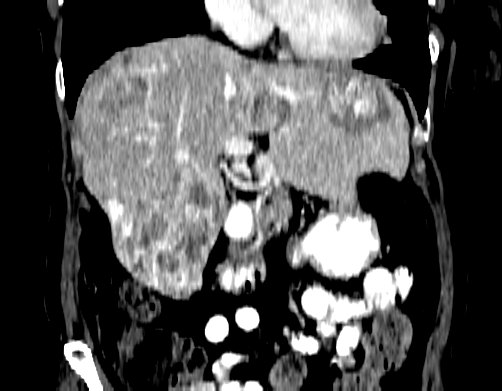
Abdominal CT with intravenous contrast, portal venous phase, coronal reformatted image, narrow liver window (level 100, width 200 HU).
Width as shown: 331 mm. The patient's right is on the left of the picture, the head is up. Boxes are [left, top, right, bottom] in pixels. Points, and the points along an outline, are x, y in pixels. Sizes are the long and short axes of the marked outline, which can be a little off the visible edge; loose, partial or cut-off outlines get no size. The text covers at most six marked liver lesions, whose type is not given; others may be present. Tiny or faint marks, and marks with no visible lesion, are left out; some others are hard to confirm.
{"findings": "There are at least six marked areas on this plane; they are parts of at least four liver lesions. (1) Lobulated heterogeneously enhancing lesion, 8.3 x 7.8 cm overall, in the liver, subcapsular, outline 194,182 217,195 220,213 213,223 196,290 186,290 183,299 168,299 166,290 152,290 151,285 139,285 136,276 129,276 129,264 116,249 105,204 114,200 126,214 135,204 155,209 164,200 181,200. (2) 5.0 x 4.4 cm lesion with heterogeneous contrast enhancement in the left hepatic lobe, subcapsular, outline 337,68 352,68 353,73 381,77 391,109 389,122 379,122 371,131 361,131 360,135 350,135 349,131 342,131 341,126 328,122 321,95 327,77 336,73. (3a) Lobulated hypoattenuating part mainly in the right lobe, at (132, 91). (4a) Hypoattenuating part in the left liver lobe, at (269, 107). This plane passes near its edge. (4b) Hypoattenuating part, in the left hepatic lobe, at (245, 67). Only its margin lies in this plane. (3b) Hypoattenuating part, 0.8 cm, in the liver, outline 122,55 133,55 132,63 123,63.", "appearance": "Lesion 1 ranges from about 75 to 175 HU. It may consist of adjoining lesions.", "impression": "Multiple liver lesions in both lobes, up to 8.3 cm here."}